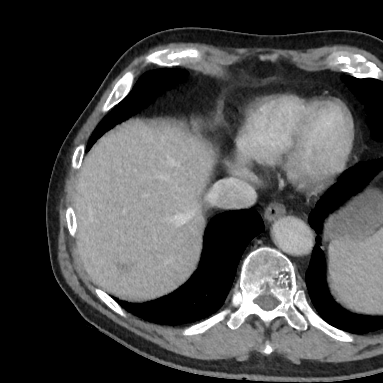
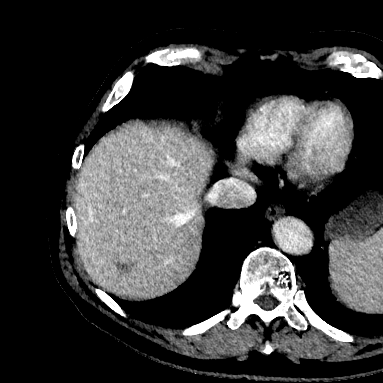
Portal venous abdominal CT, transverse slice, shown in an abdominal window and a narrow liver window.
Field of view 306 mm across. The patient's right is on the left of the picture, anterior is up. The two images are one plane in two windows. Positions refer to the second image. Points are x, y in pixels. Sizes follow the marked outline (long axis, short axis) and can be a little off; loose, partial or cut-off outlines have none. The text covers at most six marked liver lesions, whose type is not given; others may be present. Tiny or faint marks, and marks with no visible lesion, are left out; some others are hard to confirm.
Description: Oval hypoattenuating lesion in the right liver lobe, posteriorly, about 14 x 10 mm. It is hypoattenuating to the liver parenchyma by about 35 HU (65 versus 100 HU). It lies at (125, 267).
IMPRESSION: Oval hypoattenuating lesion in the right liver lobe, up to 1.4 cm here.